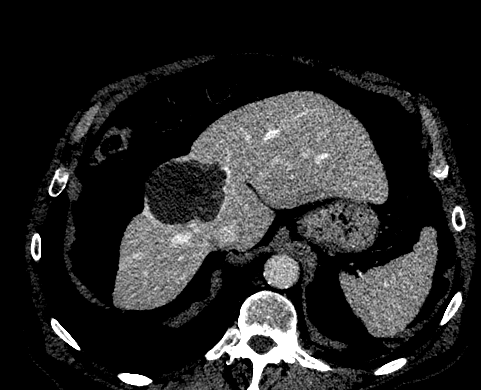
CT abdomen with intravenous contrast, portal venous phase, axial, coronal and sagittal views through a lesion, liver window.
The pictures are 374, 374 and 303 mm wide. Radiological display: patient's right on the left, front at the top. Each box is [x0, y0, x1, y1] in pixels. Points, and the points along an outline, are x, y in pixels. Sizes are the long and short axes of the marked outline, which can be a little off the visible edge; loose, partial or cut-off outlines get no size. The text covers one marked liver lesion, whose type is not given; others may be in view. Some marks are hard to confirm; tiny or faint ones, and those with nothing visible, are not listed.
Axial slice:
A hypoattenuating mass is seen in the liver, abutting the liver capsule; it measures about 6.6 x 5.0 cm on this slice. Its attenuation is about 40 HU; the adjacent liver is about 130 HU. It is well defined. Outline: 189,160 193,160 206,165 215,165 225,173 225,178 222,186 223,198 221,204 216,215 212,219 201,220 195,218 183,224 165,223 155,217 147,204 147,181 152,173 159,167 172,162 183,162.
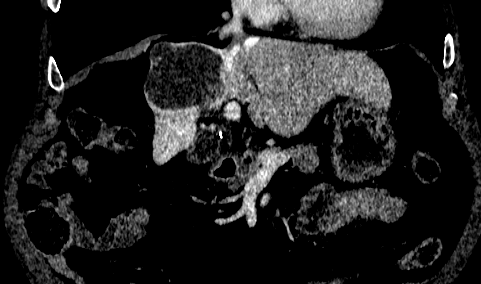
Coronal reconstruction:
6.7 x 6.0 cm. Outline: 163,42 165,44 173,45 205,46 219,55 221,59 220,66 224,67 224,72 220,73 222,81 220,101 212,101 203,106 189,106 183,108 162,108 150,101 145,84 147,76 153,66 151,53 154,46 162,44.
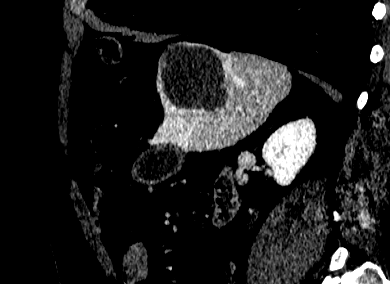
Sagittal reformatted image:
6.2 x 5.2 cm. Its outline runs through 179,44 203,46 204,48 214,51 218,55 224,76 223,84 226,91 226,98 222,106 217,108 215,111 211,112 204,110 203,108 185,108 175,106 165,94 161,79 163,57 167,49 173,45.
Conclusion: The lesion is 6.3 x 5.4 x 5.6 cm in extent (transverse x anteroposterior x craniocaudal), about 95 mL.